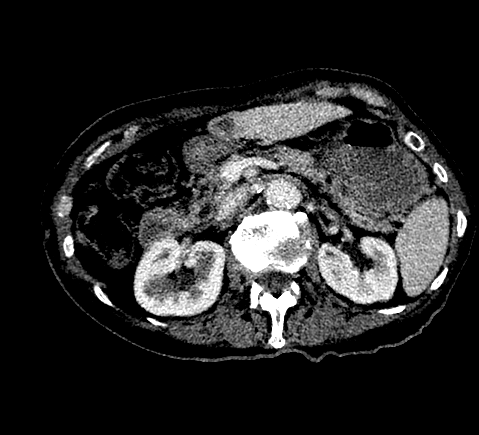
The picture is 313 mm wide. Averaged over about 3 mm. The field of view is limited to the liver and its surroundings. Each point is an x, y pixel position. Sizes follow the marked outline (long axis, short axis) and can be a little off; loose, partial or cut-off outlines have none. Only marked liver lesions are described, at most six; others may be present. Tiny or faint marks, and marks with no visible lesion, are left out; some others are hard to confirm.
CT of the liver with intravenous contrast, portal venous phase, axial image, narrow liver window (level 80, width 160 HU).
On this image: There is a poorly enhancing, hypoattenuating lesion in the liver, measuring about 1.3 x 1.1 cm. Its attenuation is about 45 HU; the adjacent liver is about 90 HU. Location on the image: (224, 125).
Summary: Poorly enhancing, hypoattenuating lesion in the liver, up to 1.3 cm here.